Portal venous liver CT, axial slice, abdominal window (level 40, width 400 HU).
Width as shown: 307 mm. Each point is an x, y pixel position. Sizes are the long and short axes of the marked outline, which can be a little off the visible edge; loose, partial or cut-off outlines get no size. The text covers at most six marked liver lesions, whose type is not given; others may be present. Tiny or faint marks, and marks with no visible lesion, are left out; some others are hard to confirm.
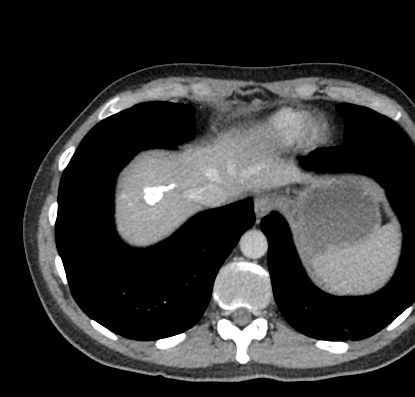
FINDINGS: Rounded markedly hyperattenuating focal lesion in the right liver lobe, about 15 by 13 mm. It contains markedly hyperattenuating material (over 300 HU).
Summary: Rounded markedly hyperattenuating focal lesion in the right liver lobe, up to 1.5 cm here.